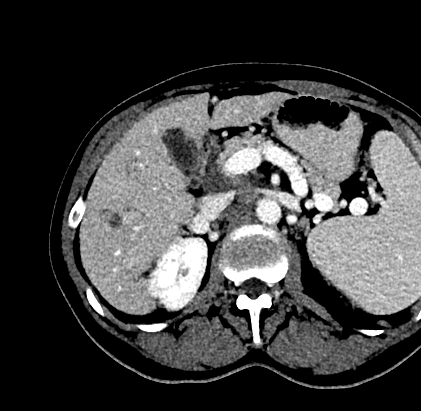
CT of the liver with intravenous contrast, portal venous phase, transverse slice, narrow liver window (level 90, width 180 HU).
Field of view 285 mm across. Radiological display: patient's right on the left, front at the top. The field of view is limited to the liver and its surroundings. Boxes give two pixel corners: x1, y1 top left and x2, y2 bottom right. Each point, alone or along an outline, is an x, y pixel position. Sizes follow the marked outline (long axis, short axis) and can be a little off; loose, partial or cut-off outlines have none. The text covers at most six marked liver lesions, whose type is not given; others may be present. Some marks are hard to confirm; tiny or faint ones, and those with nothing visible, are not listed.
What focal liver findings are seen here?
There is a hypoattenuating focal lesion in the right lobe, measuring about 16 x 10 mm.
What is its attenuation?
It is hypoattenuating to the liver parenchyma by about 40 HU (70 versus 110 HU).
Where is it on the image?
Position: x1=102 y1=210 x2=121 y2=227.